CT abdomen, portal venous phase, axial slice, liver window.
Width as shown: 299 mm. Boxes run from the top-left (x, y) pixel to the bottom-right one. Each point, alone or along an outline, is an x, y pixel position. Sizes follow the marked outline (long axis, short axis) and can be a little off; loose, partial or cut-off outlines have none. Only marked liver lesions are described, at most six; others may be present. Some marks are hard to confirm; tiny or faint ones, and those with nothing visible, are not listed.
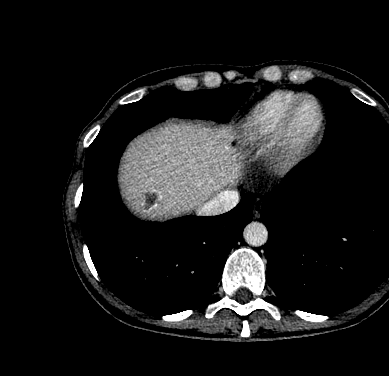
A hypoattenuating focal lesion is seen in the right hepatic lobe. It is hypoattenuating to the liver parenchyma by about 65 HU (40 versus 105 HU). Its margin is well defined. Position: (150, 198).